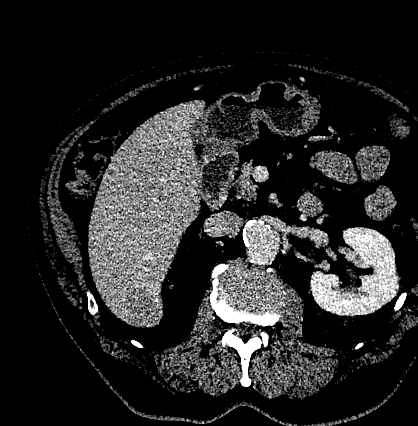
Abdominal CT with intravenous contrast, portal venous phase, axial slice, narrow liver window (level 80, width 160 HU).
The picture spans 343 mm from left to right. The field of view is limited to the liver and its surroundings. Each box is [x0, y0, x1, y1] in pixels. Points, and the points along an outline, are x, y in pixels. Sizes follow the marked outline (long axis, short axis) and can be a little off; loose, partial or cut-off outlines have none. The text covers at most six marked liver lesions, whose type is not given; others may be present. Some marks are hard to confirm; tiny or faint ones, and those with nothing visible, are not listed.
Description: A faintly hypoattenuating mass lesion is seen in the right liver lobe, posteriorly. It is larger on the slices above. It measures about 75 HU against about 90 HU in the liver around it. Location on the image: (141, 307).
Impression: Faintly hypoattenuating mass lesion in the right liver lobe.